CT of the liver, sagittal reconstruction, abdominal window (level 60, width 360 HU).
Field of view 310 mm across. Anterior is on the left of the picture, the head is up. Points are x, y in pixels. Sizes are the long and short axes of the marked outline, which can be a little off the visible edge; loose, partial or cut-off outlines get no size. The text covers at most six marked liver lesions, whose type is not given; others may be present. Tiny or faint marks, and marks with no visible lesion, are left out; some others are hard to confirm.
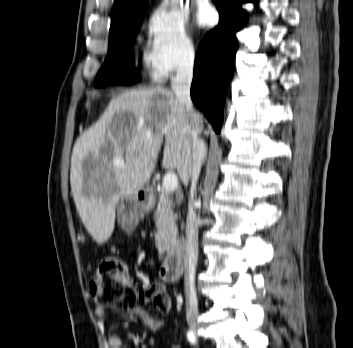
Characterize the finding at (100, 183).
Hypoattenuating mass in the left liver lobe, about 86 by 39 mm overall. Its attenuation is about 65 HU; the adjacent liver is about 125 HU. It may consist of adjoining lesions. It is well circumscribed.
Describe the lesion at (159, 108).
Oval hypoattenuating mass lesion in the liver, about 33 by 19 mm. It is hypoattenuating to the liver parenchyma by about 55 HU (65 versus 120 HU). Its margin is well defined.